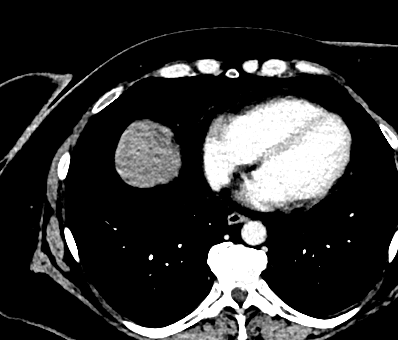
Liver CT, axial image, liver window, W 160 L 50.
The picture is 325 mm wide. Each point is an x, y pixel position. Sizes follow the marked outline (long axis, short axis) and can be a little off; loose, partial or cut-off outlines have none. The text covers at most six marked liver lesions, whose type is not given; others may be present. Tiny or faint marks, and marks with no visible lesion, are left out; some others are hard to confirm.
Hypoattenuating focal lesion in the liver. This slice passes near its upper end. Its attenuation is about 35 HU; the adjacent liver is about 55 HU. It lies at (160, 135).